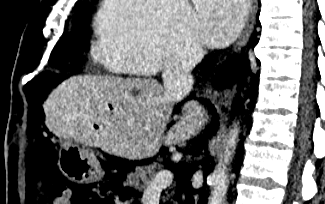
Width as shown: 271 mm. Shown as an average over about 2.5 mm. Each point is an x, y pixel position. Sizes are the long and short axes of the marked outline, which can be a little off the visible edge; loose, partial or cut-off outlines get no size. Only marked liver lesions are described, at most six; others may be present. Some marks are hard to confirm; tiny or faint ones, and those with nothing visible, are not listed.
Abdominal CT, sagittal reformatted image, liver window, W 200 L 70.
This plane shows a hypoattenuating lesion in the left liver lobe, about 0.8 cm. It is too small to characterize. It lies at (134, 92).